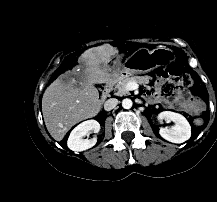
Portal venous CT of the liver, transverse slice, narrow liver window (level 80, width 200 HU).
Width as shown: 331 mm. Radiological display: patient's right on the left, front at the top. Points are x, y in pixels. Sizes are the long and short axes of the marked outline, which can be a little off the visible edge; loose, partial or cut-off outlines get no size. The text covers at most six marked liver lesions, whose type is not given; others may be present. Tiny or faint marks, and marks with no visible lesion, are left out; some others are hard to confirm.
{"findings": "This slice shows two marked areas that join into one lesion outside it. (1a) Hypoattenuating part mostly in the right hepatic lobe, at (77, 78). (1b) Poorly enhancing, hypoattenuating part, mostly in the left hepatic lobe, at (114, 65).", "appearance": "Part 1a is hypoattenuating to the liver parenchyma by about 30 HU (60 versus 90 HU)."}